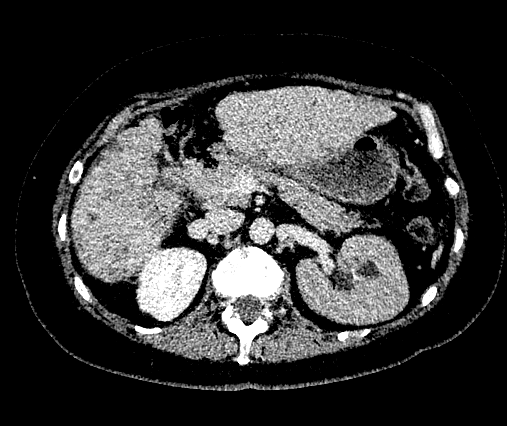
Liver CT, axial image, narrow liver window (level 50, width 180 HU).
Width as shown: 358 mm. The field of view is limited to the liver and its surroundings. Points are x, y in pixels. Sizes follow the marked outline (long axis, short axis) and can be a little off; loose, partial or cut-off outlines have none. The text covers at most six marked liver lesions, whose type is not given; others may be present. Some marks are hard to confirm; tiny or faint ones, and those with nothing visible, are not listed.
Findings: At least two marked liver lesions are seen on this slice. (1) Hypoattenuating lesion, 7 mm, in the right lobe, at (92, 217). (2) 6 mm hypoattenuating lesion in the right liver lobe, at (164, 218). Lesion 1 is too small to characterize.
Impression: Multiple liver lesions in the right lobe, up to 7 mm here.